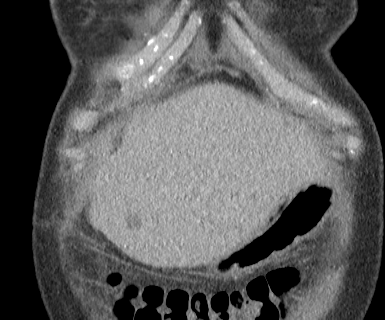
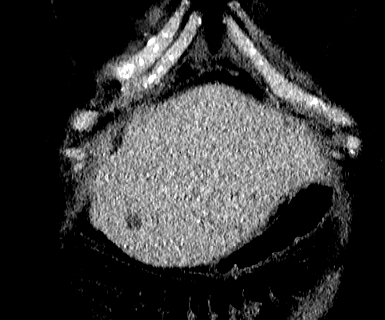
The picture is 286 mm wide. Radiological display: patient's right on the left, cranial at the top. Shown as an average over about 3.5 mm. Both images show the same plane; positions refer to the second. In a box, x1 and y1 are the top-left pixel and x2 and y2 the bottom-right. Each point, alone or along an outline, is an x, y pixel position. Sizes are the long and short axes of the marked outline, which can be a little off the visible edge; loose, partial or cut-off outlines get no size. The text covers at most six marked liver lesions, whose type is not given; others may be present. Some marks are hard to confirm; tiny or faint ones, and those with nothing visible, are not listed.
CT of the liver, coronal reformat, shown in an abdominal window and a narrow liver window.
FINDINGS: There is a rounded hypoattenuating lesion in the liver, measuring about 14 by 13 mm. It measures about 55 HU against about 95 HU in the liver around it. Location on the image: x1=126 y1=212 x2=141 y2=229.
IMPRESSION: Rounded hypoattenuating lesion in the liver, 1.4 cm on this plane.